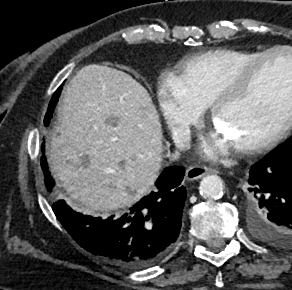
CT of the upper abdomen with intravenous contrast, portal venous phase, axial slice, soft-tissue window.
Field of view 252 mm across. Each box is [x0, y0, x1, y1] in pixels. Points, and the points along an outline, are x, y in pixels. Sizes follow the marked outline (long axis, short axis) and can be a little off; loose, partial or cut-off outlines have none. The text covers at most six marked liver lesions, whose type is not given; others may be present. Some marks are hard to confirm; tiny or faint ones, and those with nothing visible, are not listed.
FINDINGS: This slice shows at least six marked liver lesions. (1) 13 by 11 mm hypoattenuating lesion in the right lobe, within [105, 115, 119, 126]. (2) Round hypoattenuating, poorly enhancing lesion, 12 by 11 mm, in the right hepatic lobe, within [79, 154, 90, 167]. (3) Oval hypoattenuating, poorly enhancing lesion, 11 by 8 mm, in the right hepatic lobe, within [125, 186, 136, 196]. (4) Hypoattenuating lesion, 8 by 6 mm, in the right hepatic lobe, within [118, 160, 125, 168]. (5) 6 mm hypoattenuating focal lesion in the right liver lobe, within [54, 132, 60, 137]. (6) Hypoattenuating lesion, 5 mm, in the right liver lobe, within [109, 184, 114, 187]. At this size, lesions 5 and 6 are too small to characterize. Lesion 1 is hypoattenuating to the liver parenchyma by about 60 HU (60 versus 120 HU). It is well defined.
IMPRESSION: Multiple liver lesions in the right lobe, up to 1.3 cm here. All are hypoattenuating to the liver.